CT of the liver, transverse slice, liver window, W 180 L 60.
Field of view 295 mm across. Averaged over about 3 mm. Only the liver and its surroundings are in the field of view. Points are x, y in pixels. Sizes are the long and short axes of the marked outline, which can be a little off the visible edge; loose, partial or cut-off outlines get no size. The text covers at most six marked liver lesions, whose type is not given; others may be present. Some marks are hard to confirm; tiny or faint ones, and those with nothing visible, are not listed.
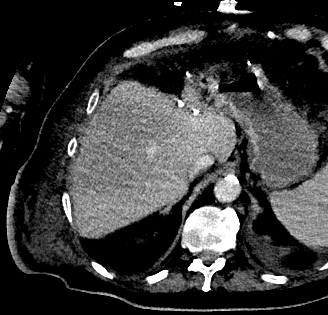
On this image: No focal liver lesion is marked on this slice.